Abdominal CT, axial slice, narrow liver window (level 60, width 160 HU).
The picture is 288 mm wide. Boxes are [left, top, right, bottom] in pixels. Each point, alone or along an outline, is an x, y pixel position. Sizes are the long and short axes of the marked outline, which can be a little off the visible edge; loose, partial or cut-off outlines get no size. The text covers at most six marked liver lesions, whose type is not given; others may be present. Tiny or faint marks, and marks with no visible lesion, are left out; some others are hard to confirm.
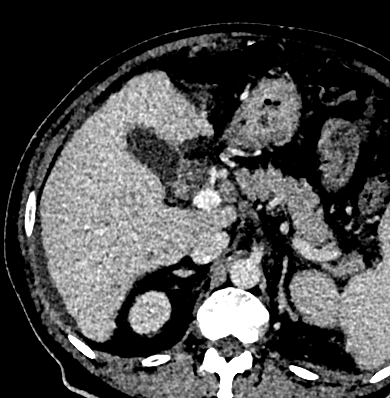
Hypoattenuating focal lesion in the right liver lobe, about 5 mm. At this size it is too small to characterize. It lies within [148, 253, 152, 258].